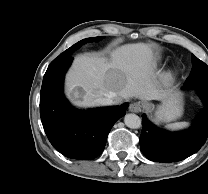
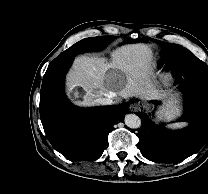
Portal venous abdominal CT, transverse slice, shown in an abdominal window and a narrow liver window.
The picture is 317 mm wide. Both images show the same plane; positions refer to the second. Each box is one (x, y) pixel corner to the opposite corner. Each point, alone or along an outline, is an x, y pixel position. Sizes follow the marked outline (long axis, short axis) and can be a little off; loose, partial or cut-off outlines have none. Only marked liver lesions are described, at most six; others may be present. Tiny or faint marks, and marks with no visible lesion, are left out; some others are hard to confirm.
At least two marked liver lesions are seen on this slice. (1) Hypoattenuating lesion, 39 by 38 mm, mostly in the left hepatic lobe, outline 109,68 115,68 116,69 119,69 123,71 125,73 125,75 126,76 126,84 125,86 119,91 112,91 111,90 109,90 107,89 103,84 103,79 104,78 105,72. (2) Rounded poorly enhancing, hypoattenuating lesion, 25 by 25 mm, mainly in the right lobe, outline 77,86 81,87 85,91 85,94 83,96 83,99 81,101 76,101 75,100 73,100 71,99 70,97 70,91 74,87 76,87. Lesion 1 measures about 70 HU against about 100 HU in the liver around it.